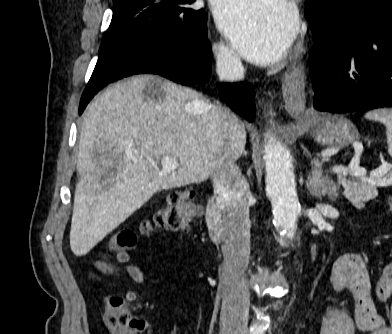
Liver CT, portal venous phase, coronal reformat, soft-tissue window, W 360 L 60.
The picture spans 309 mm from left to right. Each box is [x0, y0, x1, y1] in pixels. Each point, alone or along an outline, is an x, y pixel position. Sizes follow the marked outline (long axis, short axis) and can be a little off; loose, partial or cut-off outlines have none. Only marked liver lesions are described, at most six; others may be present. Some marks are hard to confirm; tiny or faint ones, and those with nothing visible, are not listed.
Two marked liver lesions are seen on this plane. (1) 41 x 28 mm oval hypoattenuating mass in the right liver lobe, outline 102,139 109,140 110,142 114,143 117,150 121,152 124,163 124,170 121,182 118,183 115,187 109,188 108,190 99,190 95,187 90,179 90,171 93,167 90,158 91,151 96,143. (2) Poorly enhancing, hypoattenuating lesion, 22 x 20 mm, in the right liver lobe, subcapsular, outline 150,78 158,78 164,82 166,95 163,100 143,100 141,90 145,82. Lesion 1 measures about 75 HU against about 115 HU in the liver around it.